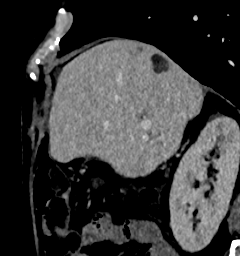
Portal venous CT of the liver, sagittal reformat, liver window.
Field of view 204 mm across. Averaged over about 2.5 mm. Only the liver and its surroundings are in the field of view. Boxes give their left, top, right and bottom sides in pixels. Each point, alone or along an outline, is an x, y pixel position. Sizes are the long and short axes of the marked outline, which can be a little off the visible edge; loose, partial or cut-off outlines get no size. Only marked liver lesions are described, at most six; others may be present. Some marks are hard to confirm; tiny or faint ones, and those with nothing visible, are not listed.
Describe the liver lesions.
Hypoattenuating lesion in the liver, about 1.8 x 1.4 cm.
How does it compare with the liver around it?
It is hypoattenuating to the liver parenchyma by about 70 HU (25 versus 95 HU). It is well circumscribed.
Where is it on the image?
Its outline runs through (154, 54) (161, 55) (167, 61) (168, 67) (166, 71) (159, 73) (154, 71) (152, 62) (152, 55).